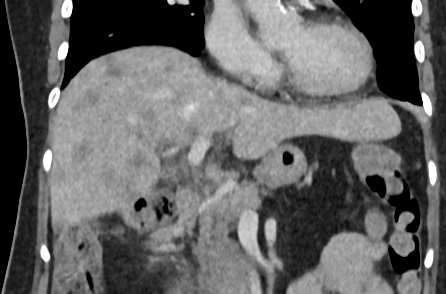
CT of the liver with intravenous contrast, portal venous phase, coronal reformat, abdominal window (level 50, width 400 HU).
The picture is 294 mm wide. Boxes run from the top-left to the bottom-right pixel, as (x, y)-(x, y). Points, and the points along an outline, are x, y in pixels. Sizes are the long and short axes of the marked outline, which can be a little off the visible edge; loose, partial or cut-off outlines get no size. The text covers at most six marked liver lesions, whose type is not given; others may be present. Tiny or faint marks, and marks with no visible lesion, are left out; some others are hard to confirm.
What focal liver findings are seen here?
This plane shows eight marked areas, which belong to seven liver lesions. (1a) Hypoattenuating part in the right liver lobe, at (126, 186). (1b) Poorly enhancing, hypoattenuating part, 1.3 x 1.2 cm, in the right hepatic lobe, within (129, 155)-(148, 172). (2) 1.4 x 1.1 cm hypoattenuating lesion in the right liver lobe, within (81, 91)-(100, 107). (3) Hypoattenuating focal lesion, in the right lobe, at (82, 151). This plane passes near its edge. (4) Hypoattenuating, poorly enhancing lesion, 1.4 x 1.2 cm, in the right liver lobe, within (106, 58)-(123, 76). (5) 1.0 x 0.9 cm poorly enhancing, hypoattenuating lesion in the liver, within (186, 126)-(198, 138).
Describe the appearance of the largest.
Part 1a measures about 70 HU against about 95 HU in the liver around it.